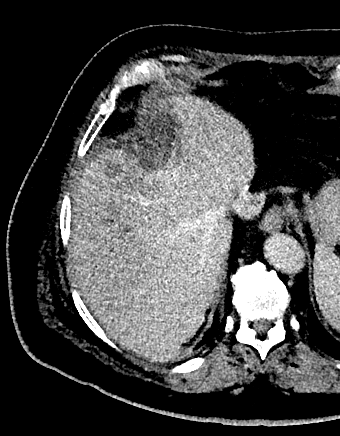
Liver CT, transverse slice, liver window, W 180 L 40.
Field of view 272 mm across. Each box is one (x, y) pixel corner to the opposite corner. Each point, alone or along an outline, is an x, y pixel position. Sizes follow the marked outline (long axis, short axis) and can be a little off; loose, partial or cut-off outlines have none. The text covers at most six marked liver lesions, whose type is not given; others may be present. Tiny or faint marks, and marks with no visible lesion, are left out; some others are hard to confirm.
One marked liver lesion appears as three separate parts on this slice. (1a) Ovoid hypoattenuating part, 65 by 49 mm, in the liver, outline 149,95 158,96 167,103 170,106 171,111 178,118 181,124 182,155 178,162 171,163 162,170 138,174 132,172 125,164 123,141 126,136 137,125 140,110 144,101. (1b) 16 by 13 mm hypoattenuating part in the right liver lobe, outline 107,162 121,165 122,172 115,177 108,177 104,173 104,165. (1c) Faintly hypoattenuating part in the right liver lobe, at (113, 212). Part 1a measures about 20 HU against about 65 HU in the liver around it.